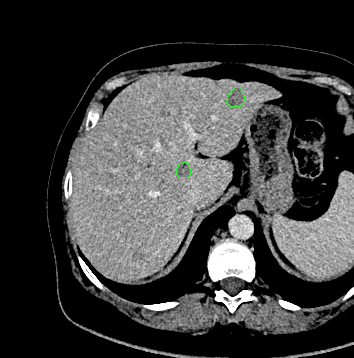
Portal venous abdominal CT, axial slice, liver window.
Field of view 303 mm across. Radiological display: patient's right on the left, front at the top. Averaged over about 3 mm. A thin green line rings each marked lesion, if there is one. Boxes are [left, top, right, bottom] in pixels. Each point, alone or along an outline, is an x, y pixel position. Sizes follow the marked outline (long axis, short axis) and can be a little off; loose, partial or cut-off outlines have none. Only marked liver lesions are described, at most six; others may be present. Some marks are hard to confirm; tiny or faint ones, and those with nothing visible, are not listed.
Two focal liver lesions are marked on this slice. (1) Ovoid hypoattenuating focal lesion, 1.7 x 1.3 cm, in the left hepatic lobe, at (236, 98). (2) 1.3 x 1.1 cm round hypoattenuating, poorly enhancing lesion in the liver, at (183, 170). Lesion 1 measures about 55 HU against about 80 HU in the liver around it.